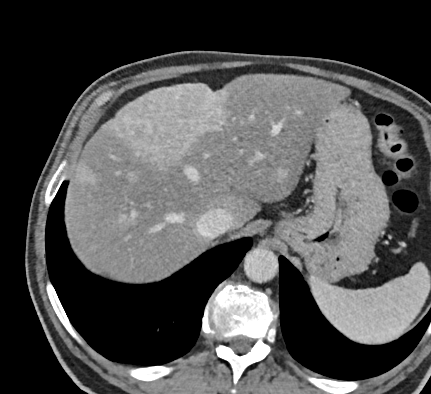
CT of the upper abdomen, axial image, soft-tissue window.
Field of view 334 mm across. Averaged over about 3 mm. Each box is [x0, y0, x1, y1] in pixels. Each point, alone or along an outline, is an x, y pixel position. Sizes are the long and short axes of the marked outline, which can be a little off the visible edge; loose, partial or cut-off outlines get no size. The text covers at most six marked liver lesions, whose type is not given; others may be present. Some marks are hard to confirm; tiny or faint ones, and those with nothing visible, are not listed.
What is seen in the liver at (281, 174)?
Hyperattenuating focal lesion in the left hepatic lobe. This slice passes near its upper end.
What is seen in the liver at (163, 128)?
Lesion in the liver.